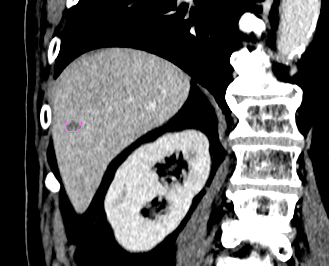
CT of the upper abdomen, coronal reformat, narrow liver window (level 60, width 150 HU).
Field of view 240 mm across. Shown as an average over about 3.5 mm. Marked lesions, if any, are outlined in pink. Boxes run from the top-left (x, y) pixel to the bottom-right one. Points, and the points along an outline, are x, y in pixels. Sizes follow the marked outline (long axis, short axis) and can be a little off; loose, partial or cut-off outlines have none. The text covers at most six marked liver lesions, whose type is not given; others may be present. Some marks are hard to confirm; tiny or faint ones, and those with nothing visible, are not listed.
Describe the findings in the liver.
An ovoid hypoattenuating focal lesion is seen in the right hepatic lobe; it measures about 1.1 x 0.8 cm on this plane.
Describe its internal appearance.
Its attenuation is about 50 HU; the adjacent liver is about 85 HU.